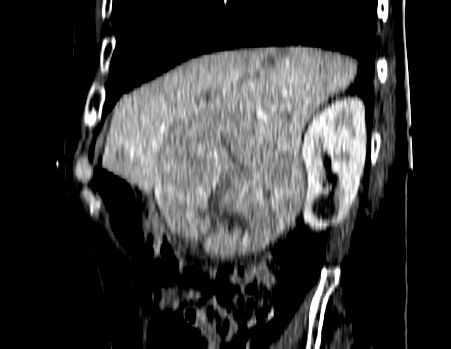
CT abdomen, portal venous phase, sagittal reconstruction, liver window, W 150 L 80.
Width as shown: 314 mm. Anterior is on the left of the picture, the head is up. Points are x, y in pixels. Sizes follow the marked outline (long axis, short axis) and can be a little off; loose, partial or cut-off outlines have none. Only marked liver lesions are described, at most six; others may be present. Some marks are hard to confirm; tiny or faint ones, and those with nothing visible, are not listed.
Findings: This plane shows at least two marked liver lesions. (1) Large slightly hypoattenuating lesion in the right liver lobe, at (224, 193). (2) Hypoattenuating lesion, in the right lobe, subcapsular, at (281, 52). Lesion 1 is hypoattenuating to the liver parenchyma by about 15 HU (90 versus 105 HU). It shows heterogeneous contrast enhancement, from about 50 to 110 HU.
IMPRESSION: Multiple liver lesions in the right lobe.